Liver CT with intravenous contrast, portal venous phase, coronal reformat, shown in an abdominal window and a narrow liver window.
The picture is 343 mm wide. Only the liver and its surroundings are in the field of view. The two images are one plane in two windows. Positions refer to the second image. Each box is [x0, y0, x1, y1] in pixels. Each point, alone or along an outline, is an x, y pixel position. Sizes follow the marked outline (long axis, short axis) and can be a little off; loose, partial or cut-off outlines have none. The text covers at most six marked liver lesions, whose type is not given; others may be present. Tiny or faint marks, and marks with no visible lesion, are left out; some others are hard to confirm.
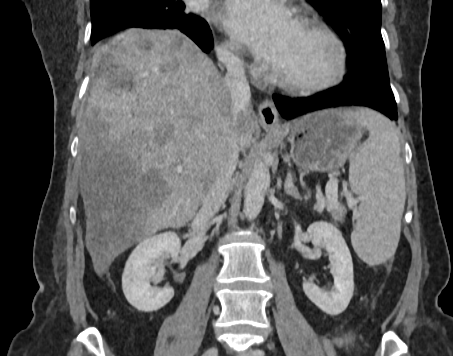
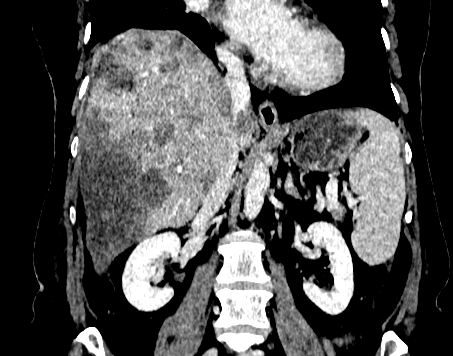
- Findings: There are nine marked areas on this plane; they are parts of five liver lesions. (1a) Large lobulated poorly enhancing, hypoattenuating part, in the right hepatic lobe, abutting the liver capsule, at (120, 194). (1b) 36 by 25 mm hypoattenuating, poorly enhancing part in the right liver lobe, within [97, 51, 135, 93]. (2) Hypoattenuating lesion in the liver, at (243, 122). (1c) Poorly enhancing, hypoattenuating part, 16 by 11 mm, in the right lobe, within [153, 127, 171, 145]. (3) 13 by 12 mm hypoattenuating focal lesion in the right liver lobe, within [137, 38, 152, 52]. (1d) Round hypoattenuating part, 13 by 12 mm, in the liver, within [170, 36, 185, 50].
- Appearance: Part 1a is hypoattenuating to the liver parenchyma by about 45 HU (35 versus 80 HU). It could be a cluster of lesions or two adjacent lesions that have merged.
- Impression: Multiple liver lesions. All are hypoattenuating to the liver.